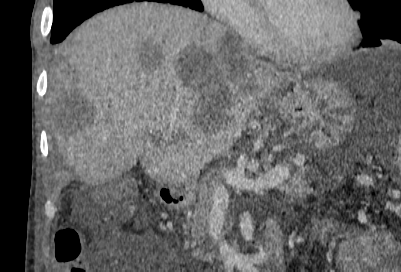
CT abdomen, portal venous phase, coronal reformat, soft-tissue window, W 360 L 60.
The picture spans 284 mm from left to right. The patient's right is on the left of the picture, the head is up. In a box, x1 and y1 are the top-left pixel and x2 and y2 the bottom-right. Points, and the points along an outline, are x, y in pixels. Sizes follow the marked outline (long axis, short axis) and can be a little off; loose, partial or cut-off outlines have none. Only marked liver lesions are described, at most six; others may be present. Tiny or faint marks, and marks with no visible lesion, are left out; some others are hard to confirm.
Findings: This plane shows three marked areas, which belong to two liver lesions. (1a) Lobulated poorly enhancing, hypoattenuating part in the liver, 78 x 61 mm overall, outline 225,30 236,31 250,48 255,62 259,90 252,95 240,95 234,92 229,109 229,121 219,131 204,135 195,131 191,121 196,93 183,84 177,77 177,58 180,52 188,45 194,42 212,44. (2) Lobulated poorly enhancing, hypoattenuating lesion, 51 x 34 mm overall, in the right liver lobe, outline 68,65 74,66 78,72 78,80 73,85 93,103 95,115 91,125 83,131 75,135 63,136 54,131 50,125 48,107 55,96 65,91 72,84 62,73 63,69. (1b) Rounded poorly enhancing, hypoattenuating part, 23 x 20 mm, mainly in the right lobe, outline 145,40 157,42 162,47 164,57 161,67 157,70 145,70 139,63 137,50 141,42. Part 1a measures about 35 HU against about 80 HU in the liver around it. It may consist of adjoining lesions.
Summary: Multiple liver lesions, up to 7.8 cm here. All are hypoattenuating to the liver.